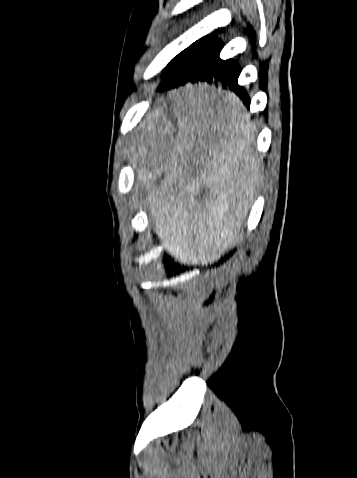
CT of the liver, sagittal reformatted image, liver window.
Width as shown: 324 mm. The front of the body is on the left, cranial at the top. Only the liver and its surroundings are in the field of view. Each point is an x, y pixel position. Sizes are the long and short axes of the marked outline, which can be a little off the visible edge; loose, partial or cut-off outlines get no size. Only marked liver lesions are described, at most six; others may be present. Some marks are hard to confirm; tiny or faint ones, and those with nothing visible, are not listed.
One marked liver lesion appears as two separate parts on this plane. (1a) Large part in the right hepatic lobe, at (210, 137). (1b) Hypoattenuating part, 12 x 10 mm, in the right liver lobe, at (203, 194).